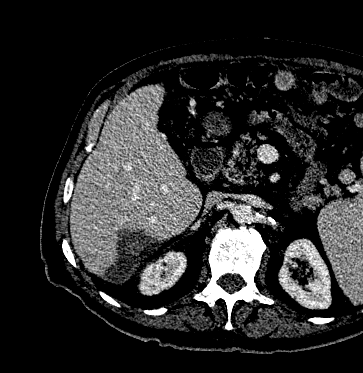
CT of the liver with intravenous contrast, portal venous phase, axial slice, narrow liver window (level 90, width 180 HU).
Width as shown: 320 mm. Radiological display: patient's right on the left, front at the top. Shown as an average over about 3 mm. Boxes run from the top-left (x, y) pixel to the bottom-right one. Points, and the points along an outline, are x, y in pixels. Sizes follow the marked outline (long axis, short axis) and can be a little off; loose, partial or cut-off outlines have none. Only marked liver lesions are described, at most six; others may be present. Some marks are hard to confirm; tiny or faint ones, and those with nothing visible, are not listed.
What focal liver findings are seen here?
There is a poorly enhancing, hypoattenuating mass in the right hepatic lobe, toward the back.
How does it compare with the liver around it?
Its attenuation is about 35 HU; the adjacent liver is about 95 HU.
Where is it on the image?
Position: (132, 245).